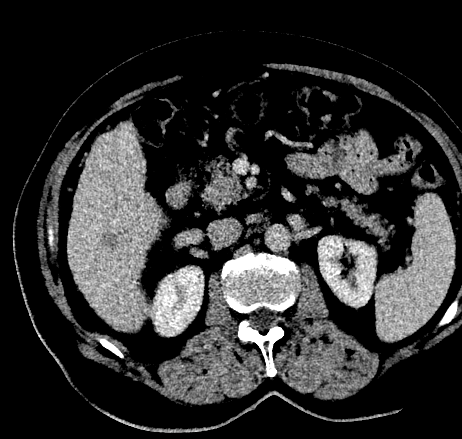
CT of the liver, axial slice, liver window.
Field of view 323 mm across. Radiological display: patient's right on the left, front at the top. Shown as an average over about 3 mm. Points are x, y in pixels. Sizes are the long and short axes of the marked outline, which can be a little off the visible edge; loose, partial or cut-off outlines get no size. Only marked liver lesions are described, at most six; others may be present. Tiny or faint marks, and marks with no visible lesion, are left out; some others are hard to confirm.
FINDINGS: Hypoattenuating focal lesion in the right hepatic lobe, about 1.3 x 1.1 cm. It measures about 60 HU against about 80 HU in the liver around it. Position: (110, 240).
Impression: Hypoattenuating focal lesion in the right hepatic lobe, up to 1.3 cm here.